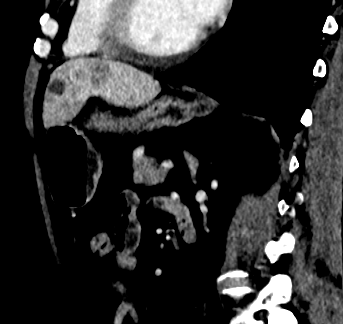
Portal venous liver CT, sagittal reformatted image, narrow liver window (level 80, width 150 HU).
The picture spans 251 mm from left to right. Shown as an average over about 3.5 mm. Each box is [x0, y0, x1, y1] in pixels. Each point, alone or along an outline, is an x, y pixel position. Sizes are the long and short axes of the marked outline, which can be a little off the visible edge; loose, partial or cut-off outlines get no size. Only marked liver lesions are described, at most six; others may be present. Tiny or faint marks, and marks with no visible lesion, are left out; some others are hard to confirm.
- Findings: This plane shows at least two marked liver lesions. (1) 22 x 17 mm hypoattenuating lesion in the left lobe, within [88, 59, 110, 87]. (2) Hypoattenuating, poorly enhancing lesion, in the left hepatic lobe, subcapsular, at (57, 88). Only its margin lies in this plane.
- Appearance: Lesion 1's attenuation is about 75 HU; the adjacent liver is about 100 HU.
- Impression: Multiple liver lesions in the left lobe.